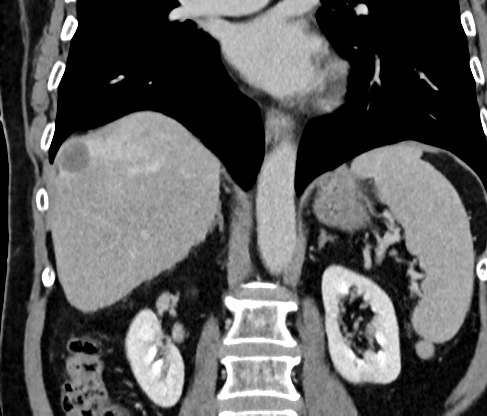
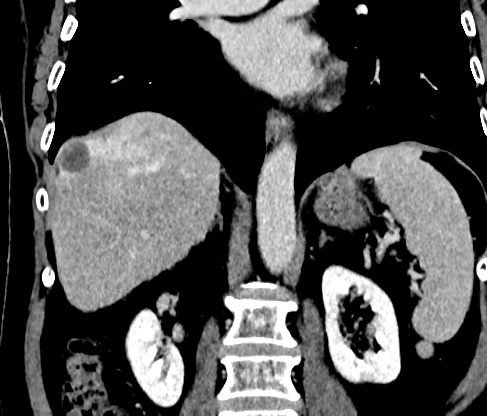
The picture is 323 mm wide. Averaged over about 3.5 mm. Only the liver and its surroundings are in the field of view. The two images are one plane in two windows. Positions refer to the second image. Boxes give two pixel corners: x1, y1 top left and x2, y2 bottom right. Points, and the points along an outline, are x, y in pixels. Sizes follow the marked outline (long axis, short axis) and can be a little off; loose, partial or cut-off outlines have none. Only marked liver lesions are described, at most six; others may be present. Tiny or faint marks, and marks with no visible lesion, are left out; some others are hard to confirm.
Portal venous abdominal CT, coronal reformatted image, soft-tissue window, then liver window.
{"findings": "Hypoattenuating, poorly enhancing lesion in the right hepatic lobe, about 22 by 20 mm.", "appearance": "It is hypoattenuating to the liver parenchyma by about 40 HU (50 versus 90 HU).", "position": "Its edge follows 74,142 83,143 88,152 87,166 81,172 66,171 62,168 60,162 63,149 70,143.", "impression": "Hypoattenuating, poorly enhancing lesion in the right hepatic lobe, up to 2.2 cm here."}